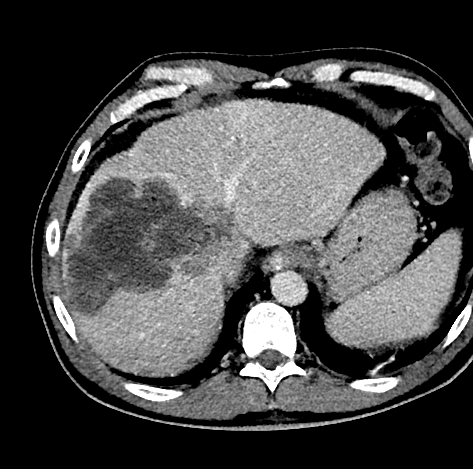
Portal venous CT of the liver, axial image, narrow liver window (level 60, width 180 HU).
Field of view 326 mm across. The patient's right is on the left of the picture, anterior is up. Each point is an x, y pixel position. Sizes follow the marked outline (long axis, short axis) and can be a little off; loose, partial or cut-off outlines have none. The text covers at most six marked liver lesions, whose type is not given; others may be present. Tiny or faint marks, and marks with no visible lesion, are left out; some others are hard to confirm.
{"findings": "Hypoattenuating lesion mostly in the right hepatic lobe, about 12.8 x 8.3 cm.", "appearance": "Its attenuation is about 30 HU; the adjacent liver is about 85 HU.", "impression": "Hypoattenuating lesion, 12.8 cm, mostly in the right hepatic lobe."}